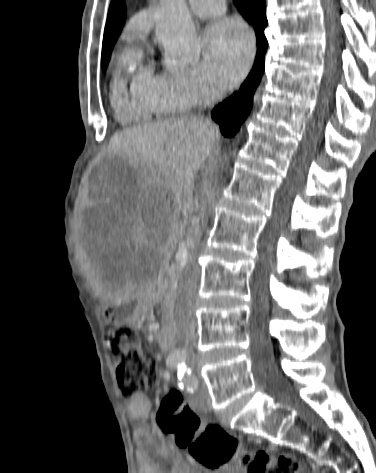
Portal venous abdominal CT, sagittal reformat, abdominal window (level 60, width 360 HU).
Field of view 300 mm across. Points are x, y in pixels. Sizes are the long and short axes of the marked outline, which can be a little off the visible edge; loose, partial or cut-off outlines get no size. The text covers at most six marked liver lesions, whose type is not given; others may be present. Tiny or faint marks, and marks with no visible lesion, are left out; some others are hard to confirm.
Description: This plane shows a hypoattenuating, poorly enhancing mass mainly in the left lobe, about 115 x 79 mm. Its attenuation is about 40 HU; the adjacent liver is about 80 HU.
Impression: Hypoattenuating, poorly enhancing mass mainly in the left lobe, 11.5 cm on this plane.